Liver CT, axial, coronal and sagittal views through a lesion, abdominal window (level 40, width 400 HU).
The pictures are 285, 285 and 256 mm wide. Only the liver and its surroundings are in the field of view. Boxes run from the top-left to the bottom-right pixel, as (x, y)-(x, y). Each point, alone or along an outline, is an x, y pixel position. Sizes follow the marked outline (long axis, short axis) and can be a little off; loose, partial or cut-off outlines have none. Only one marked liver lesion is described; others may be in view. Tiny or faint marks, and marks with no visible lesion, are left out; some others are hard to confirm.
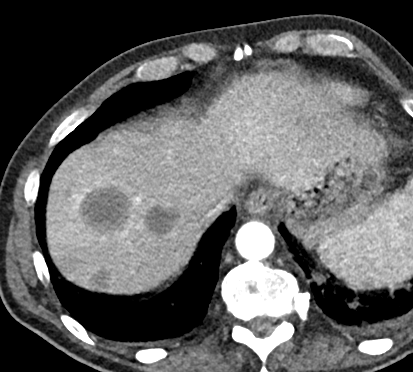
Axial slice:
There is a hypoattenuating lesion in the right hepatic lobe, measuring about 2.5 x 2.1 cm. It measures about 30 HU against about 100 HU in the liver around it. It is well defined. Its bounding box is (145, 206)-(179, 235).
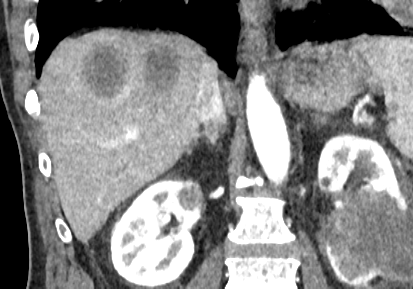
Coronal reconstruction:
3.6 x 2.4 cm. Location on the image: (144, 44)-(178, 95).
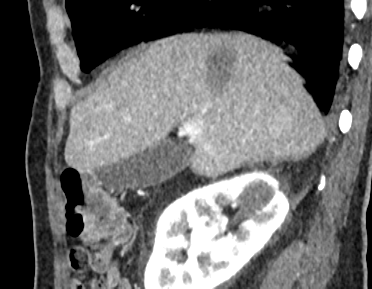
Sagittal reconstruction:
3.7 x 2.1 cm. It lies within (205, 44)-(236, 95).
Conclusion: The lesion spans 25 mm transverse, 22 mm anteroposterior and 36 mm craniocaudal, volume about 9.8 mL.